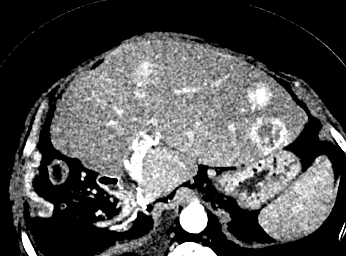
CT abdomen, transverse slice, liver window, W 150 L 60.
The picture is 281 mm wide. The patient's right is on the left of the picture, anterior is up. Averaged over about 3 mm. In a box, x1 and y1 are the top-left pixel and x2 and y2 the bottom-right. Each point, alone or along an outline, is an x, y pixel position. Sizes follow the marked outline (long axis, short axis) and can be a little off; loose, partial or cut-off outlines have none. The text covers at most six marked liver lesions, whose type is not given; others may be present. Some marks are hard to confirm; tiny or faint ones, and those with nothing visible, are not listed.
- Findings: Two focal liver lesions are marked on this slice. (1) 2.7 x 2.2 cm heterogeneous focal lesion in the liver, outline 262,121 271,121 274,125 275,124 282,125 285,131 285,138 278,146 263,146 255,140 254,127 259,122. (2) Hyperattenuating focal lesion in the liver, at (256, 98).
- Appearance: Lesion 1 is heterogeneous, ranging from about 45 to 135 HU.
- Impression: Two liver lesions on this slice.